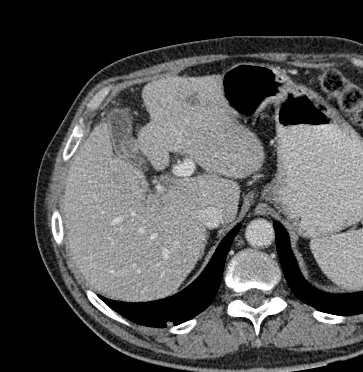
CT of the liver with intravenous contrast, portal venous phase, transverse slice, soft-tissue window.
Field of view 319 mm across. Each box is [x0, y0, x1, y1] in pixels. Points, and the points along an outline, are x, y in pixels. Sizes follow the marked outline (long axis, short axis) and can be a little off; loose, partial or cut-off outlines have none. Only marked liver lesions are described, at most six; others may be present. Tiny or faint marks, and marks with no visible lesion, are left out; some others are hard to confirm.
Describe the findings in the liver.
Hypoattenuating, poorly enhancing focal lesion in the left hepatic lobe. This slice passes near its lower end.
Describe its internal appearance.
It is hypoattenuating to the liver parenchyma by about 50 HU (45 versus 95 HU).
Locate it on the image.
It lies at (193, 99).